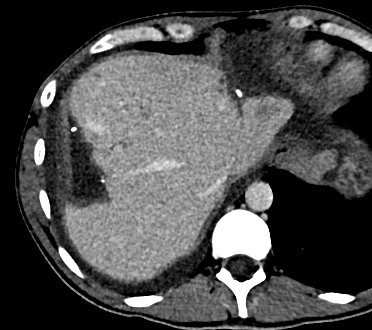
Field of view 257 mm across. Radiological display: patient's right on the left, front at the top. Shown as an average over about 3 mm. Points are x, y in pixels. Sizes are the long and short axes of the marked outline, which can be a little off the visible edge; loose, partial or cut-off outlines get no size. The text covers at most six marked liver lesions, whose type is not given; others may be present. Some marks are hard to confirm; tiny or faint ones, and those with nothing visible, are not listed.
Abdominal CT with intravenous contrast, portal venous phase, axial image, liver window, W 180 L 90.
On this image: This slice shows at least two marked liver lesions. (1) 19 by 14 mm faintly hypoattenuating lesion in the left liver lobe, at (266, 109). (2) Hypoattenuating focal lesion in the liver, at (146, 114). Lesion 1 is hypoattenuating to the liver parenchyma by about 15 HU (85 versus 100 HU).
Summary: Multiple liver lesions, up to 1.9 cm here.